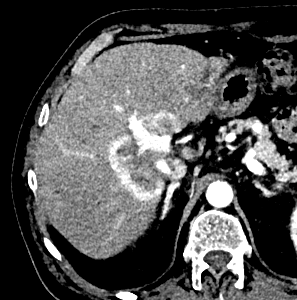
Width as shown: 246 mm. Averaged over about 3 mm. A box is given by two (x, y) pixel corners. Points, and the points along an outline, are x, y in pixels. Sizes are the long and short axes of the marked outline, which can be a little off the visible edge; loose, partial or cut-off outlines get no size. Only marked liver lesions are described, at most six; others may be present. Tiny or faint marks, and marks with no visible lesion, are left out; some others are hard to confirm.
CT of the upper abdomen, transverse slice, narrow liver window (level 60, width 200 HU).
This slice shows two marked areas that join into one lesion outside it. (1a) Part mainly in the right lobe, at (140, 164). (1b) Hypoattenuating part in the liver, at (166, 125). Part 1a is heterogeneous, ranging from about 40 to 100 HU.